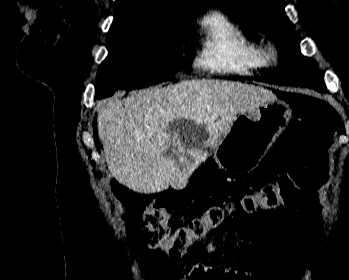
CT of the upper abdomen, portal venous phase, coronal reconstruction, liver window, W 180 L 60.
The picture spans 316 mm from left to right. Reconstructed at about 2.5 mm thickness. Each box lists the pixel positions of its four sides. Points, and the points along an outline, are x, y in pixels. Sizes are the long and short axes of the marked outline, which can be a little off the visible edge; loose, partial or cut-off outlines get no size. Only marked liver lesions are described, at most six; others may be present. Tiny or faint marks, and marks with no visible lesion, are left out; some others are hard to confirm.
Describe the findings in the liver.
This plane shows a hypoattenuating, poorly enhancing lesion in the left liver lobe, about 4.7 x 3.9 cm.
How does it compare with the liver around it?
It measures about 35 HU against about 80 HU in the liver around it.
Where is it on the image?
Its bounding box is left=163, top=118, right=209, bottom=169.